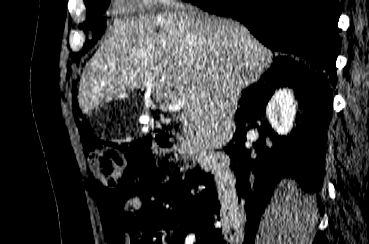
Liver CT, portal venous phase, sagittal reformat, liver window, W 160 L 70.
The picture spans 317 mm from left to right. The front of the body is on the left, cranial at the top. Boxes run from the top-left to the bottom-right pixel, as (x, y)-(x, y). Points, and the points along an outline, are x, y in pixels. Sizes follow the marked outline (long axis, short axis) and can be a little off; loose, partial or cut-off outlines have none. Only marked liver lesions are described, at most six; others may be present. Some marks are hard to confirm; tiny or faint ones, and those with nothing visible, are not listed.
{"findings": "There is a hypoattenuating lesion in the liver.", "appearance": "It is hypoattenuating to the liver parenchyma by about 20 HU (70 versus 90 HU). It could be a cluster of lesions or two adjacent lesions that have merged.", "position": "(138, 13).", "impression": "Hypoattenuating lesion in the liver."}